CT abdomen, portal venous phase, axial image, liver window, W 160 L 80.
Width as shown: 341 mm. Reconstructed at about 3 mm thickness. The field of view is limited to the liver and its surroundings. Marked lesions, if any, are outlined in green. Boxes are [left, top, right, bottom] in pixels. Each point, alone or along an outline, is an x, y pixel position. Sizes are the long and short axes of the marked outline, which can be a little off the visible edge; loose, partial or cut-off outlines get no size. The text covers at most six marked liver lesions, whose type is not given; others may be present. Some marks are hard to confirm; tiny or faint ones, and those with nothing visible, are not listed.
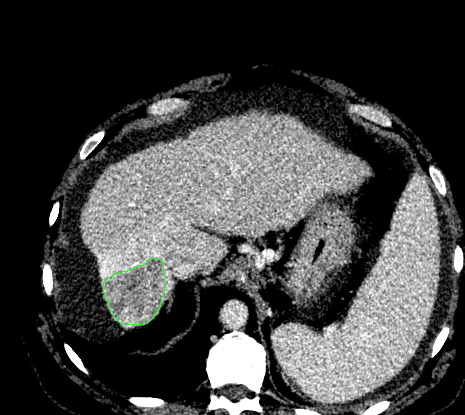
Findings: A hypoattenuating mass is seen mostly in the right hepatic lobe; it measures about 5.4 x 4.3 cm on this slice. Its attenuation is about 90 HU; the adjacent liver is about 115 HU.
IMPRESSION: Hypoattenuating mass mostly in the right hepatic lobe, up to 5.4 cm here.